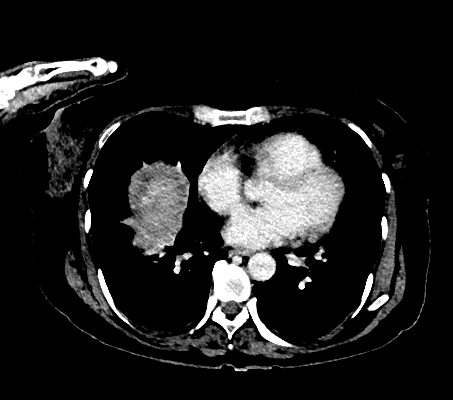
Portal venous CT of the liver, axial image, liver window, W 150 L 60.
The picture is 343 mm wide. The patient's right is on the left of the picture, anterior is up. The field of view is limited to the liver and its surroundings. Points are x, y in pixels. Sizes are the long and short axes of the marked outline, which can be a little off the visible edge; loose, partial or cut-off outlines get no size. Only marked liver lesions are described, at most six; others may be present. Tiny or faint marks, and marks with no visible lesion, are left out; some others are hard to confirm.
Findings: This slice shows a hypoattenuating lesion in the right hepatic lobe. This slice passes near its upper end. Its attenuation is about 45 HU; the adjacent liver is about 65 HU. It lies at (140, 191).
Impression: Hypoattenuating lesion in the right hepatic lobe on this slice.